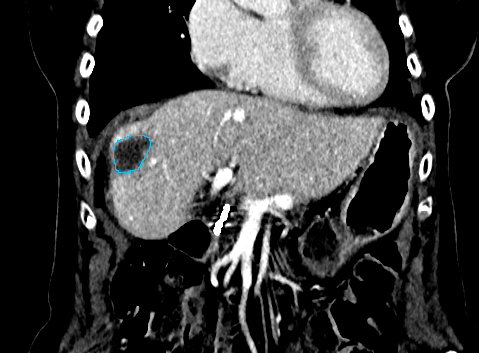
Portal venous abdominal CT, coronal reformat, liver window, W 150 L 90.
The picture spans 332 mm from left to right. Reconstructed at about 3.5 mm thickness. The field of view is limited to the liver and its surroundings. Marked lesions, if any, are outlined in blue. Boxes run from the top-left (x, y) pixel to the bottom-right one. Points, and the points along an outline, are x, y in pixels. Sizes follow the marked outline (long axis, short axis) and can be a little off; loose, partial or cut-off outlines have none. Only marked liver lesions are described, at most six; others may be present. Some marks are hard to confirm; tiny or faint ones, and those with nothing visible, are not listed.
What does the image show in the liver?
This plane shows a hypoattenuating, poorly enhancing lesion in the right liver lobe, about 3.1 x 2.2 cm.
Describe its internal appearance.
It is hypoattenuating to the liver parenchyma by about 70 HU (40 versus 110 HU).